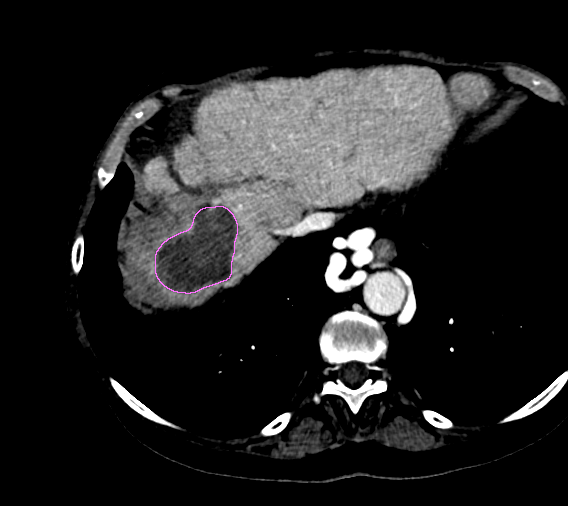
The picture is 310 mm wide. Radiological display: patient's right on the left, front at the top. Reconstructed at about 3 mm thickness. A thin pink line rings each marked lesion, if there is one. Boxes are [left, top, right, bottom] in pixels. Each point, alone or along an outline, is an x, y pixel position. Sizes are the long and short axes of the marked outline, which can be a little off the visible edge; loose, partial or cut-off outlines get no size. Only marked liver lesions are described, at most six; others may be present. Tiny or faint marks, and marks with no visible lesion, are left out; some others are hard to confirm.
Liver CT, portal venous phase, axial image, narrow liver window (level 100, width 200 HU).
- Findings: Ovoid poorly enhancing, hypoattenuating lesion in the right hepatic lobe, about 5.4 x 3.6 cm.
- Appearance: Its attenuation is about 45 HU; the adjacent liver is about 105 HU.
- Impression: Ovoid poorly enhancing, hypoattenuating lesion in the right hepatic lobe, up to 5.4 cm here.